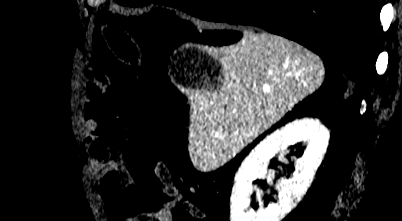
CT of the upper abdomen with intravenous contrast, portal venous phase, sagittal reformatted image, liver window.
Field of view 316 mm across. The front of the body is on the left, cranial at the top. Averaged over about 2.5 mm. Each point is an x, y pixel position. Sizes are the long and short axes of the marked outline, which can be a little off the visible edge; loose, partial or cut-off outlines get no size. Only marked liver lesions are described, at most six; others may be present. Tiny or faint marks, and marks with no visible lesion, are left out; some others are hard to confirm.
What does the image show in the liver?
A hypoattenuating, poorly enhancing lesion is seen in the right hepatic lobe, subcapsular; it measures about 45 by 35 mm on this plane.
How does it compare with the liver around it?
Its attenuation is about 45 HU; the adjacent liver is about 130 HU.